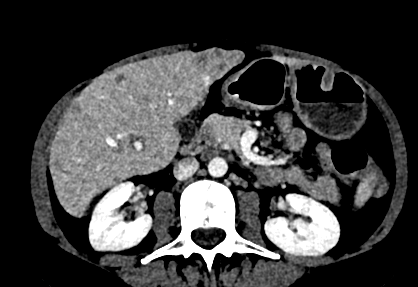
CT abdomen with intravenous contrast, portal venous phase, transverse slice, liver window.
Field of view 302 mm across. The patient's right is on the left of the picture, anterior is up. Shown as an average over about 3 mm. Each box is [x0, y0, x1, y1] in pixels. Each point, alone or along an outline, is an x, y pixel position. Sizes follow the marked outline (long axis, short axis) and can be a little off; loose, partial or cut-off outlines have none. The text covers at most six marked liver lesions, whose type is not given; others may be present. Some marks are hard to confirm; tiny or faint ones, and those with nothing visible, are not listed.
This slice shows at least two marked liver lesions. (1) Hypoattenuating lesion, in the left hepatic lobe, at (203, 58). This slice passes near its lower end. (2) Hypoattenuating lesion, in the liver, at (120, 78). This slice passes near its lower end.